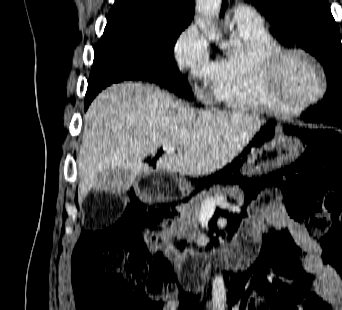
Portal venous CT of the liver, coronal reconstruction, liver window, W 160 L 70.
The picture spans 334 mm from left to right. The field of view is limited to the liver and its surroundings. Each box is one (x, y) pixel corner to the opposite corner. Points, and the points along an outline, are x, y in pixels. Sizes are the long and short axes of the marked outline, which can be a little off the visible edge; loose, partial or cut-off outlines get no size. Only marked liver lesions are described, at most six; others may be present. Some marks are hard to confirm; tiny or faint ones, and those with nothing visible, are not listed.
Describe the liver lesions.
There is a hypoattenuating lesion in the right lobe, measuring about 37 by 32 mm.
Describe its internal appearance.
Its attenuation is about 70 HU; the adjacent liver is about 95 HU.
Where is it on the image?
Location on the image: (94, 169) to (130, 196).